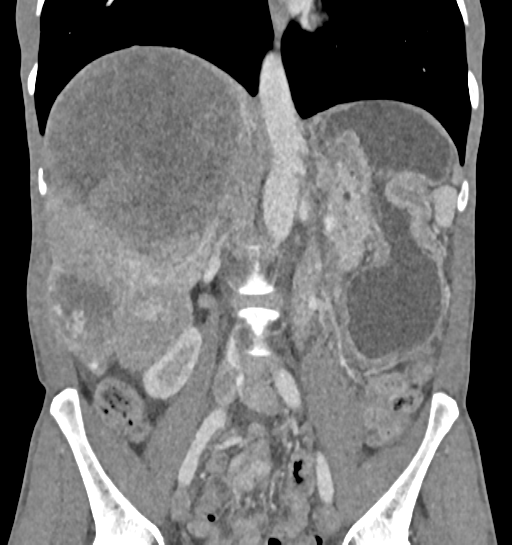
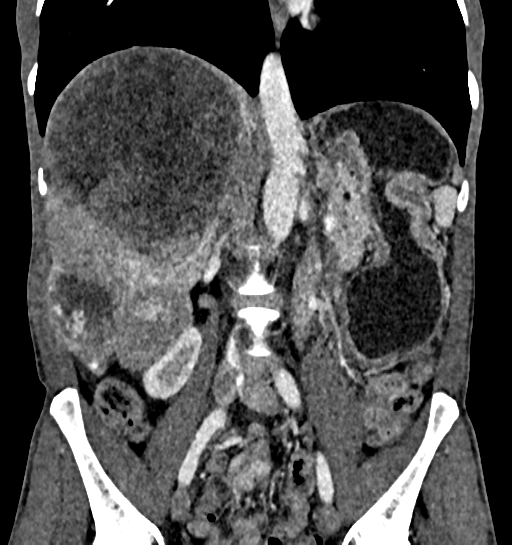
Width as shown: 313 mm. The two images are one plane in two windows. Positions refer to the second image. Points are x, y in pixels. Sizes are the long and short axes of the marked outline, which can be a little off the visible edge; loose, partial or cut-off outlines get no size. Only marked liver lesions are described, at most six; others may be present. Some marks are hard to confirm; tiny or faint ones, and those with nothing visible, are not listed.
Portal venous liver CT, coronal reformatted image, shown in an abdominal window and a narrow liver window.
FINDINGS: Two marked liver lesions are seen on this plane. (1) Large hypoattenuating, poorly enhancing mass, mainly in the right lobe, at (142, 143). (2) Large lobulated hypoattenuating lesion in the right lobe, at (154, 319). Lesion 1 is hypoattenuating to the liver parenchyma by about 55 HU (40 versus 95 HU).
IMPRESSION: Multiple liver lesions in the right lobe.